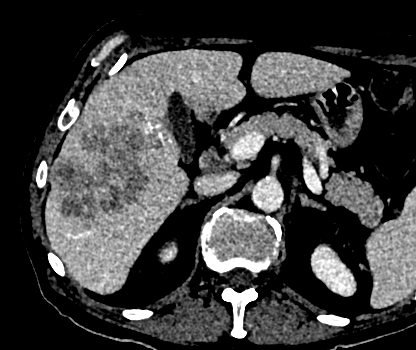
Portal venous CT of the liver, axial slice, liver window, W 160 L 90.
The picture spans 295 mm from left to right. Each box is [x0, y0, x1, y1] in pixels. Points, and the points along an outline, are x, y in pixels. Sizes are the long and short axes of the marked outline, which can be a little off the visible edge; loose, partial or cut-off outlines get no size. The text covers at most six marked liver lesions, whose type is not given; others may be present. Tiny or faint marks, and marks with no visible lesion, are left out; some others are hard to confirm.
On this image: This slice shows a hypoattenuating mass lesion mostly in the right hepatic lobe, about 94 by 61 mm. Its attenuation is about 80 HU; the adjacent liver is about 110 HU. Outline: 135,118 156,122 163,129 164,140 163,148 148,160 148,181 140,196 119,211 99,215 89,225 76,217 62,214 61,192 54,184 52,176 56,164 62,160 82,160 87,156 81,144 81,136 94,124 130,123.
Impression: Hypoattenuating mass lesion mostly in the right hepatic lobe, 9.4 cm on this slice.